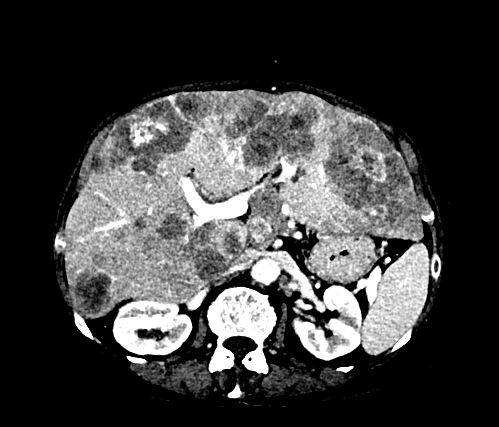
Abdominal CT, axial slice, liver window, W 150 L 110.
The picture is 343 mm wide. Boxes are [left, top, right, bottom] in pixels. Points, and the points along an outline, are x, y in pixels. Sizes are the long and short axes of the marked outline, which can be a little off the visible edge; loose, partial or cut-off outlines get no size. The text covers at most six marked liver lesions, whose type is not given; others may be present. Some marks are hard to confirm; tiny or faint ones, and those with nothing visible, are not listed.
- Findings: There are eight marked areas on this slice; they are parts of two liver lesions. (1a) 82 x 50 mm hypoattenuating part in the left hepatic lobe, within [324, 122, 414, 228]. (1b) 81 x 42 mm heterogeneous part in the liver, within [108, 94, 212, 174]. (1c) Hypoattenuating part in the left liver lobe, 64 x 48 mm overall, within [226, 99, 317, 167]. (1d) Hypoattenuating part, in the liver, at (194, 241). (2) Rounded hypoattenuating lesion, 31 x 26 mm, in the right liver lobe, toward the back, within [73, 272, 110, 314]. (1e) Hypoattenuating part, 18 x 14 mm, in the liver, within [222, 232, 242, 256].
- Appearance: Part 1a measures about 105 HU against about 135 HU in the liver around it. It is heterogeneous, ranging from about 80 to 140 HU.
- Impression: Multiple liver lesions in both lobes.